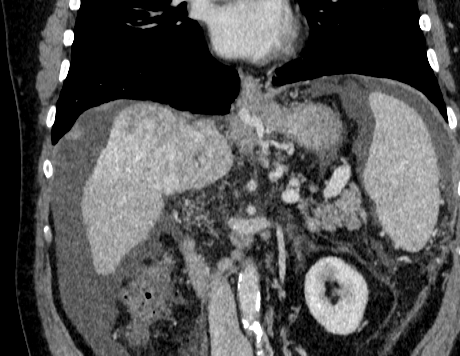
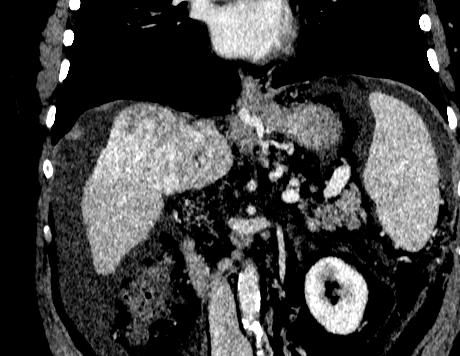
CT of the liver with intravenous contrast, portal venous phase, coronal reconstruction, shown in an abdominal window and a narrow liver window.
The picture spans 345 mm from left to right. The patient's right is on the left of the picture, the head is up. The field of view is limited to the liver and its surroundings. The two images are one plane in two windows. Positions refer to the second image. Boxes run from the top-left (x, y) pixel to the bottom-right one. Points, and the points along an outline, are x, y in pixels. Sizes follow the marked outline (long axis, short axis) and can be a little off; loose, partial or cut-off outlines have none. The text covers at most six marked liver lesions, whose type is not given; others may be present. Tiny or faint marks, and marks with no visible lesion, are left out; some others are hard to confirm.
Description: There is a hypoattenuating lesion mainly in the right lobe. It measures about 100 HU against about 120 HU in the liver around it. It enhances unevenly, from about 70 to 140 HU. Location on the image: (151, 126).
Conclusion: Hypoattenuating lesion mainly in the right lobe on this plane.